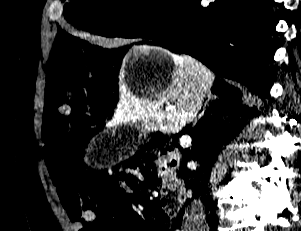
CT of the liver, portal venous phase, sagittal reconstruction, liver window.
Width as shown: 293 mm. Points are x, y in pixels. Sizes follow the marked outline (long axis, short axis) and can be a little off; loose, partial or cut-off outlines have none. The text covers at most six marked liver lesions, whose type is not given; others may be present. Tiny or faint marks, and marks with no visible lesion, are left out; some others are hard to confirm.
There is a round hypoattenuating mass in the liver, measuring about 5.6 x 5.1 cm. Its attenuation is about 30 HU; the adjacent liver is about 110 HU.